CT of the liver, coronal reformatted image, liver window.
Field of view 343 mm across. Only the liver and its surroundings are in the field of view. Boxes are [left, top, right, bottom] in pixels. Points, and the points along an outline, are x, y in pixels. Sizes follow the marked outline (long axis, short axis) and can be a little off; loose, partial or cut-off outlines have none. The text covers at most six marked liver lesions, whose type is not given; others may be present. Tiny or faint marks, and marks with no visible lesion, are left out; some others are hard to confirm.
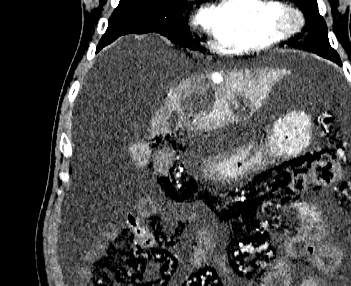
Description: Two focal liver lesions are marked on this plane. (1) Hypoattenuating lesion, in the left hepatic lobe, at (197, 96). (2) Hypoattenuating focal lesion, 2.4 x 2.0 cm, in the left lobe, within [230, 94, 250, 116]. Lesion 1 measures about 30 HU against about 50 HU in the liver around it.
IMPRESSION: Two liver lesions in the left lobe on this plane.